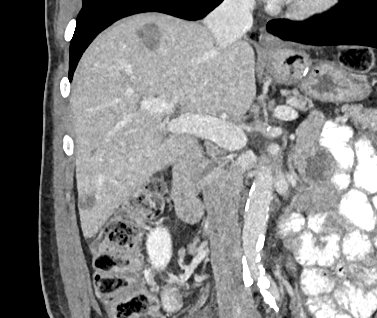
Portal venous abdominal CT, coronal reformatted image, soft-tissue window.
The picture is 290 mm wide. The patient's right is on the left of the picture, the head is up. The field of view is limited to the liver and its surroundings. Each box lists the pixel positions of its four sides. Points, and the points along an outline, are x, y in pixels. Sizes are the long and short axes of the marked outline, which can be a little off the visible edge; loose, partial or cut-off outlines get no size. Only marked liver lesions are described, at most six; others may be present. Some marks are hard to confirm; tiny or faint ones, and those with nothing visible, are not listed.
On this image: Two marked liver lesions are seen on this plane. (1) Hypoattenuating, poorly enhancing focal lesion, 22 x 17 mm, in the right lobe, outline (150, 22) (154, 23) (159, 31) (159, 44) (158, 47) (154, 50) (150, 50) (145, 47) (137, 34) (137, 31) (140, 28) (146, 23). (2) 14 x 13 mm round hypoattenuating, poorly enhancing lesion in the right lobe, subcapsular, outline (84, 194) (92, 194) (95, 198) (95, 204) (91, 209) (83, 209) (80, 206) (80, 198). Lesion 1 is hypoattenuating to the liver parenchyma by about 55 HU (55 versus 110 HU). Its margin is well defined.
Impression: Two liver lesions in the right lobe, the largest 2.2 cm on this plane.